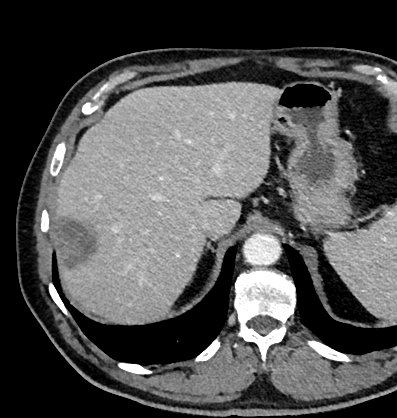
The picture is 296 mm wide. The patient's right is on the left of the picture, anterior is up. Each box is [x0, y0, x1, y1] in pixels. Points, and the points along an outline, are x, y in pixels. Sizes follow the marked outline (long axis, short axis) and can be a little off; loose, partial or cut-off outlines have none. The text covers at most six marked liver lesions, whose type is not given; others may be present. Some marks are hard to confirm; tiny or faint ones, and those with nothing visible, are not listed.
Liver CT, transverse slice, soft-tissue window, W 350 L 50.
Description: Hypoattenuating mass lesion in the right liver lobe. This slice passes near its upper end. It is hypoattenuating to the liver parenchyma by about 60 HU (35 versus 95 HU). It lies at (76, 241).
Summary: Hypoattenuating mass lesion in the right liver lobe.